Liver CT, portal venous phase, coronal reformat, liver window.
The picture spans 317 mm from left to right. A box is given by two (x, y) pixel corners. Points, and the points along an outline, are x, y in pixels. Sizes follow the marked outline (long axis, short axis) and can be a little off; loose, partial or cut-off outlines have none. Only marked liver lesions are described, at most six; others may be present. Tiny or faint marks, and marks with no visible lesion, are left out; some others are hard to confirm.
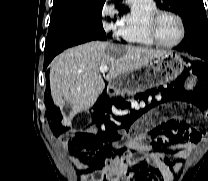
This plane shows at least two marked liver lesions. (1) Oval hypoattenuating lesion, 3.4 x 2.5 cm, in the left liver lobe, outline (110, 42) (113, 42) (114, 43) (121, 43) (121, 44) (125, 47) (125, 50) (126, 51) (125, 54) (122, 55) (121, 57) (119, 57) (118, 58) (110, 57) (109, 55) (107, 55) (105, 53) (105, 47) (108, 44) (108, 43). (2) 2.4 x 1.9 cm poorly enhancing, hypoattenuating lesion in the right lobe, outline (64, 102) (69, 102) (69, 103) (71, 104) (72, 106) (72, 115) (70, 116) (65, 116) (63, 115) (61, 111) (61, 106) (62, 104) (64, 103). Lesion 1's attenuation is about 70 HU; the adjacent liver is about 95 HU.